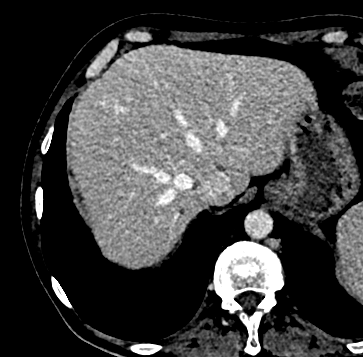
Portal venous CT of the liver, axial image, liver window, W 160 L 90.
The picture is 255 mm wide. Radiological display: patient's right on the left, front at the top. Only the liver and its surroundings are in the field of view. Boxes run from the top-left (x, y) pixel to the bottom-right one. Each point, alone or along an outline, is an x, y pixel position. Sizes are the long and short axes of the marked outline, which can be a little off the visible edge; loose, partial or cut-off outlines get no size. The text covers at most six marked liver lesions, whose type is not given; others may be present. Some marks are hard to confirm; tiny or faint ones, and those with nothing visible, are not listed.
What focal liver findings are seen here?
This slice shows a hypoattenuating focal lesion in the right hepatic lobe, about 4 mm. At this size it is too small to characterize.
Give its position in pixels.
Position: (180, 210) to (183, 214).